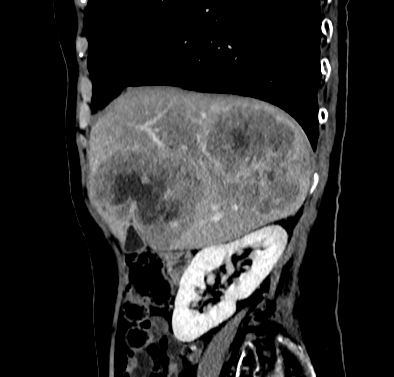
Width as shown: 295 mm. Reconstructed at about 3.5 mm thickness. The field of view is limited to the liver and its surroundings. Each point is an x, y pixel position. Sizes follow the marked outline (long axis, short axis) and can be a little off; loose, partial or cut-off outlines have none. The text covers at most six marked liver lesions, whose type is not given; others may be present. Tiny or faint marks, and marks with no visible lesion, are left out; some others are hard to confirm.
Portal venous abdominal CT, sagittal reformat, liver window, W 180 L 80.
FINDINGS: This plane shows two marked liver lesions. (1) Hypoattenuating lesion, 8.2 x 6.9 cm, in the liver, at (162, 193). (2) Large mildly hypoattenuating lesion, in the right hepatic lobe, at (253, 143). Lesion 1's attenuation is about 60 HU; the adjacent liver is about 85 HU. It enhances only in part, measuring from about 25 to 80 HU.
Impression: Multiple liver lesions.